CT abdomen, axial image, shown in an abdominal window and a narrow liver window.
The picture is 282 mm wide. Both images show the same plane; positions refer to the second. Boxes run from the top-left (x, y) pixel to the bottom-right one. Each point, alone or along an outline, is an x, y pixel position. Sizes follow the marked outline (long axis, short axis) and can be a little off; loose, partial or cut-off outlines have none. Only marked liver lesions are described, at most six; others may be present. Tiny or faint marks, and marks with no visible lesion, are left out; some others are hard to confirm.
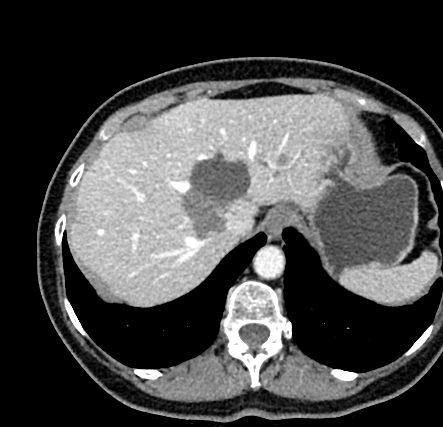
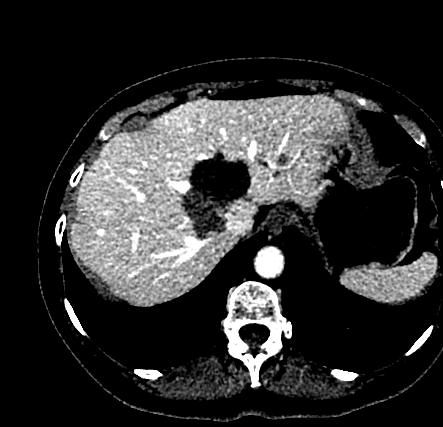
This slice shows two marked liver lesions. (1) Hypoattenuating mass, 5.6 x 3.6 cm, in the liver, outline 217,154 220,154 228,161 242,162 245,164 249,183 245,192 227,207 224,213 225,223 223,229 212,232 201,238 195,234 192,221 184,209 183,201 184,197 191,189 191,176 196,164 213,159. (2) Hypoattenuating lesion in the left liver lobe, at (281, 160). It is larger on the slices below. Lesion 1's attenuation is about 30 HU; the adjacent liver is about 140 HU. It is heterogeneous, ranging from about 5 to 75 HU. Its margin is well defined.